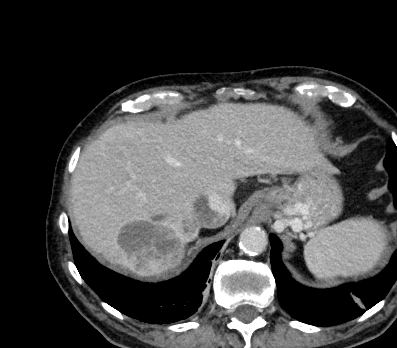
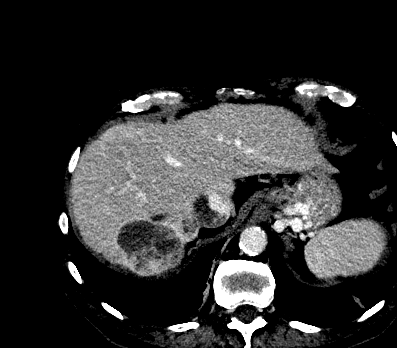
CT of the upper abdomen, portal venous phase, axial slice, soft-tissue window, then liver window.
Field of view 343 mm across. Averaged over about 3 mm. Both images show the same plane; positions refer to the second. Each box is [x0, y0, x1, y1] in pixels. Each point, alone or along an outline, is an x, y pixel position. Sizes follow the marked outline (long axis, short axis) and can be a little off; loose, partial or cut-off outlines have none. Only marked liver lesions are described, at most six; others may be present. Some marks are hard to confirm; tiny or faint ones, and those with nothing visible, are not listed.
{"findings": "One marked liver lesion appears as three separate parts on this slice. (1a) Poorly enhancing, hypoattenuating part, in the right liver lobe, toward the back, at (146, 242). (1b) Hypoattenuating part, 35 by 25 mm overall, in the liver, outline 199,197 204,197 206,199 208,212 215,214 218,218 218,222 214,226 200,224 197,226 193,233 189,234 184,232 182,229 183,221 191,218 194,204. (1c) Hypoattenuating part in the right hepatic lobe, at (161, 217).", "appearance": "Part 1a measures about 55 HU against about 110 HU in the liver around it."}